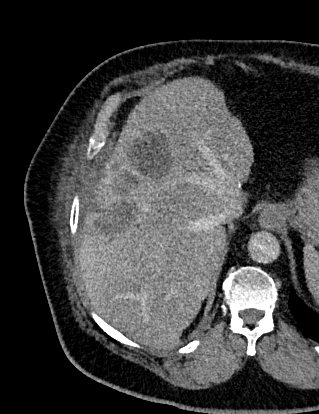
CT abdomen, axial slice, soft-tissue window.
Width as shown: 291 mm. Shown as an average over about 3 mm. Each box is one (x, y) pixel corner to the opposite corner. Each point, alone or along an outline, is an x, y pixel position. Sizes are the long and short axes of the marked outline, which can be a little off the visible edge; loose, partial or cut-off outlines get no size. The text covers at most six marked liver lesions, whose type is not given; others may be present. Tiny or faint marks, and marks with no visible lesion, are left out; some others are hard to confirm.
There is a hypoattenuating mass mostly in the right hepatic lobe, measuring about 107 x 44 mm overall. Its attenuation is about 35 HU; the adjacent liver is about 75 HU. It may consist of adjoining lesions. Its outline runs through 146,132 157,132 166,137 173,166 159,179 141,176 125,196 135,204 135,220 123,232 104,234 95,227 94,221 103,209 121,198 112,188 111,167 115,165 137,175 128,152 133,140.